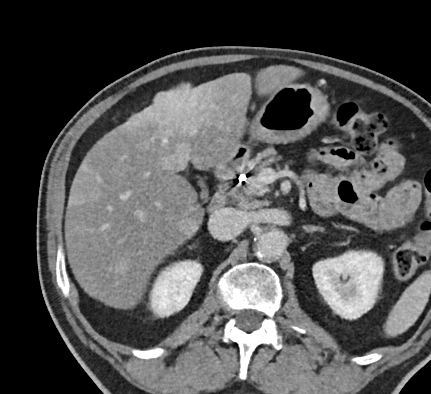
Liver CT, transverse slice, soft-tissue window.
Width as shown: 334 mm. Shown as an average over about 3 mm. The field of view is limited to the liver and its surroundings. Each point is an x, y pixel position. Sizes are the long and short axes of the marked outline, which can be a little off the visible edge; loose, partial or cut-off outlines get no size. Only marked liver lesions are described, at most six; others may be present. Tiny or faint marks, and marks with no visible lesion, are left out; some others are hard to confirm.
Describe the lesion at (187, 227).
Hyperattenuating lesion in the right hepatic lobe, subcapsular. It is hyperattenuating to the liver parenchyma by about 35 HU (90 versus 55 HU).
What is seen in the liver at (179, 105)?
Lesion in the liver, subcapsular. It is heterogeneous, ranging from about 60 to 135 HU. Its outline is notched, as when neighboring lesions touch.
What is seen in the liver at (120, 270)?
Hyperattenuating lesion in the right hepatic lobe, toward the back.